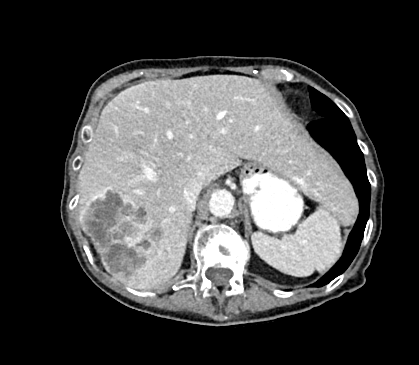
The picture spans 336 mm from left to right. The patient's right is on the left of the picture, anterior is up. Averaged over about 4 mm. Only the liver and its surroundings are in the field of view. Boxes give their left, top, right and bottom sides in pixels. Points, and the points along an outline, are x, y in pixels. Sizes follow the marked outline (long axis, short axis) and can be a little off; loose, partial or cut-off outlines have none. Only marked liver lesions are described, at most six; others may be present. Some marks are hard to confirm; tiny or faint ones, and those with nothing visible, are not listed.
CT abdomen, axial slice, soft-tissue window, W 350 L 50.
{"findings": "This slice shows two marked liver lesions. (1) 71 x 54 mm hypoattenuating lesion in the right liver lobe, within left=84, top=191, right=161, bottom=276. (2) Hypoattenuating lesion mainly in the right lobe, at (136, 147). This slice passes near its upper end.", "appearance": "Lesion 1 measures about 70 HU against about 135 HU in the liver around it. Its attenuation is heterogeneous, from about 35 to 140 HU.", "impression": "Two liver lesions in the right lobe, the largest 7.1 cm on this slice."}